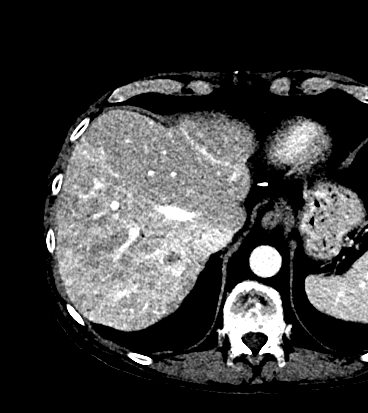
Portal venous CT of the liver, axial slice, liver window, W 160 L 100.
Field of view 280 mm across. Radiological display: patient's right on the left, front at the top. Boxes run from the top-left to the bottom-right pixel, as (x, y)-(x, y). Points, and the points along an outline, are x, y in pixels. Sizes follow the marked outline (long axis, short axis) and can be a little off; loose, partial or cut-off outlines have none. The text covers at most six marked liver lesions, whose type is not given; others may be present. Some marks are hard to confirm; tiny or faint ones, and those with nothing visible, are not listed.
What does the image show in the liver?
This slice shows a hypoattenuating lesion in the right hepatic lobe, about 12 x 8 mm.
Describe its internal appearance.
It is well circumscribed.
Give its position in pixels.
It lies within (165, 252)-(179, 263).